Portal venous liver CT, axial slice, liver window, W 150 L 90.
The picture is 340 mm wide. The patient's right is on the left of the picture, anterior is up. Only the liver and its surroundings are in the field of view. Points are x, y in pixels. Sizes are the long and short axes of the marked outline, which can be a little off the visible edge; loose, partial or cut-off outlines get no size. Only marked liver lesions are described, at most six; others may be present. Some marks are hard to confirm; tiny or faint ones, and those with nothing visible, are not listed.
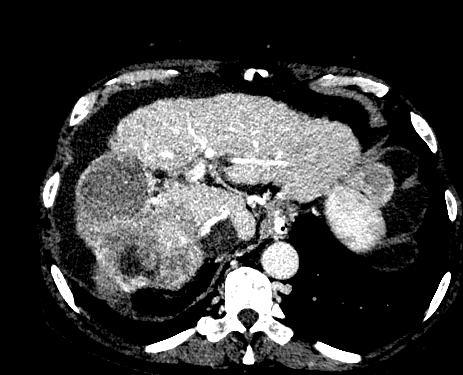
Findings: Two marked liver lesions are seen on this slice. (1) Round hypoattenuating mass, 59 by 50 mm, in the right liver lobe, at (112, 187). (2) Hypoattenuating mass lesion, in the right lobe, at (137, 254). Lesion 1 measures about 80 HU against about 110 HU in the liver around it.
Summary: Multiple liver lesions in the right lobe.